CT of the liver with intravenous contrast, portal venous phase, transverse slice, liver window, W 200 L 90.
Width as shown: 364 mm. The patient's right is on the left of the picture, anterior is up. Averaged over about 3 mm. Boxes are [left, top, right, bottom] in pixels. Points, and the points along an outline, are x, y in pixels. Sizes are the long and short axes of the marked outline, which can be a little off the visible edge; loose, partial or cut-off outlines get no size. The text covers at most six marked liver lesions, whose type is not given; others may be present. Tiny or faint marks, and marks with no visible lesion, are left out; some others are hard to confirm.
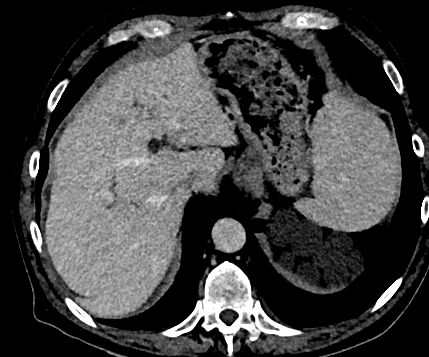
Description: Two marked liver lesions are seen on this slice. (1) Hypoattenuating lesion, in the liver, at (155, 145). (2) 5 mm hypoattenuating focal lesion in the liver, within [133, 101, 138, 106]. Lesion 2 is too small to characterize. Lesion 1's attenuation is about 25 HU; the adjacent liver is about 100 HU.
Conclusion: Multiple liver lesions.